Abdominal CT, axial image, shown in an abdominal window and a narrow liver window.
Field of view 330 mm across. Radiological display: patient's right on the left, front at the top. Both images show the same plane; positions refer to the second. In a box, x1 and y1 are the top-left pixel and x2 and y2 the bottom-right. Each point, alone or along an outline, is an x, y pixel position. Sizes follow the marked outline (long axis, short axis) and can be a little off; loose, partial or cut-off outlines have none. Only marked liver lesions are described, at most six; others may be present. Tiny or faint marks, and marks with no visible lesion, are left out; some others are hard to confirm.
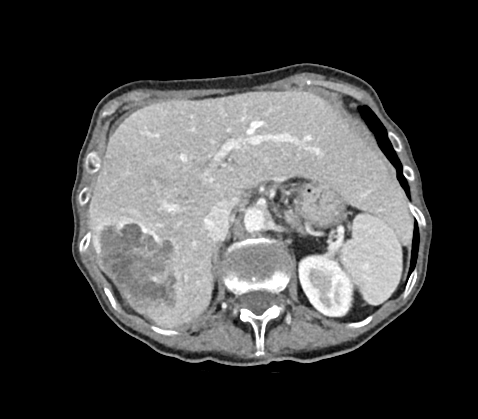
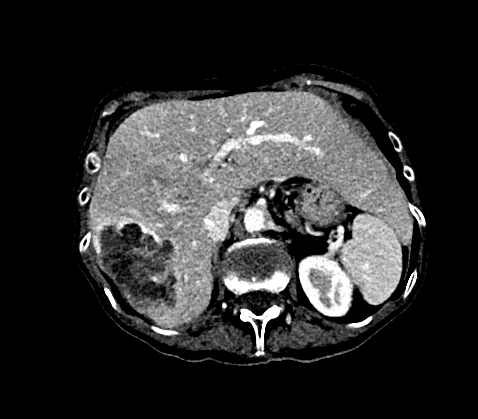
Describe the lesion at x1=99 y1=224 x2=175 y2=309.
Hypoattenuating lesion in the right liver lobe, about 71 x 49 mm. It is hypoattenuating to the liver parenchyma by about 75 HU (65 versus 140 HU). It is heterogeneous, ranging from about 30 to 115 HU.
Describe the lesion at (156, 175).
Hypoattenuating focal lesion in the right liver lobe. This slice passes near its upper end. Its attenuation is about 110 HU; the adjacent liver is about 135 HU.